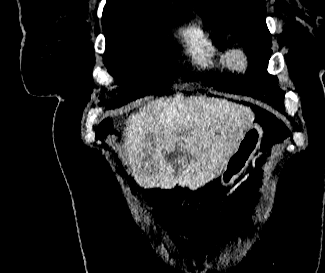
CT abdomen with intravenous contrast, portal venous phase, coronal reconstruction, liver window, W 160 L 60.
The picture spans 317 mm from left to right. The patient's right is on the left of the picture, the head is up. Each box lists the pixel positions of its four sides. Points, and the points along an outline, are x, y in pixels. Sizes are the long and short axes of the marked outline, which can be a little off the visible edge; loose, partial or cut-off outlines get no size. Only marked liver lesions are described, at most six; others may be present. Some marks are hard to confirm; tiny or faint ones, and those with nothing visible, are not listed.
On this image: This plane shows three marked areas, which belong to two liver lesions. (1a) Hypoattenuating, poorly enhancing part, in the left hepatic lobe, at (176, 159). (1b) Slightly hypoattenuating part in the liver, at (146, 167). (2) Hypoattenuating lesion in the left hepatic lobe, at (150, 138). Part 1a measures about 55 HU against about 85 HU in the liver around it. It may consist of adjoining lesions.
Summary: Multiple liver lesions. All are hypoattenuating to the liver.